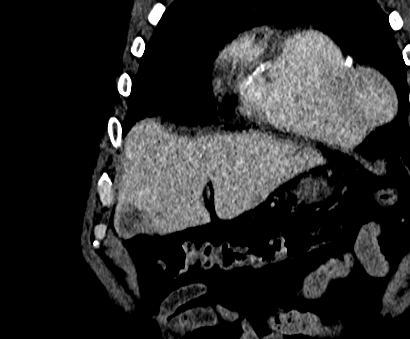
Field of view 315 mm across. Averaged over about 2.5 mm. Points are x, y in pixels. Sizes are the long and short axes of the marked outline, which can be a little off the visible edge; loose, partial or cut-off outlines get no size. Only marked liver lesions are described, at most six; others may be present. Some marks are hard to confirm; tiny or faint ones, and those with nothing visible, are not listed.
Abdominal CT, coronal reformat, liver window.
- Findings: Rounded hypoattenuating focal lesion in the right liver lobe, about 25 x 21 mm.
- Appearance: Its attenuation is about 50 HU; the adjacent liver is about 85 HU.
- Impression: Rounded hypoattenuating focal lesion, 2.5 cm, in the right liver lobe.